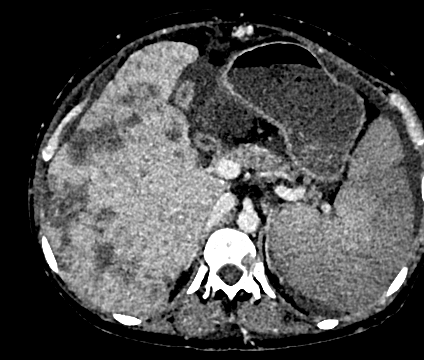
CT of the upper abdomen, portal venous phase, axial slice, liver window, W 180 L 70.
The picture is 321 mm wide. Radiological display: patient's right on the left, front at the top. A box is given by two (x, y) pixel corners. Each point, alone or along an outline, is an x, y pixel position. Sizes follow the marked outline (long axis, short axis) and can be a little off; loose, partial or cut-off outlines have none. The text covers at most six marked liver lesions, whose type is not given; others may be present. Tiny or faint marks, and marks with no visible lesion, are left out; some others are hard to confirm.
This slice shows three marked areas, which belong to two liver lesions. (1a) Large hypoattenuating part in the right hepatic lobe, at (71, 206). (1b) Large lobulated hypoattenuating part, mainly in the right lobe, at (110, 136). (2) Poorly enhancing, hypoattenuating lesion, 1.6 x 1.3 cm, in the liver, within (166, 122)-(182, 142). Part 1a is hypoattenuating to the liver parenchyma by about 40 HU (55 versus 95 HU). It enhances only in part, measuring from about 30 to 90 HU. Its outline is notched, as when neighboring lesions touch.